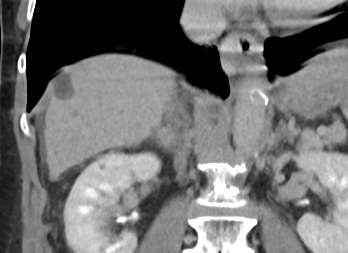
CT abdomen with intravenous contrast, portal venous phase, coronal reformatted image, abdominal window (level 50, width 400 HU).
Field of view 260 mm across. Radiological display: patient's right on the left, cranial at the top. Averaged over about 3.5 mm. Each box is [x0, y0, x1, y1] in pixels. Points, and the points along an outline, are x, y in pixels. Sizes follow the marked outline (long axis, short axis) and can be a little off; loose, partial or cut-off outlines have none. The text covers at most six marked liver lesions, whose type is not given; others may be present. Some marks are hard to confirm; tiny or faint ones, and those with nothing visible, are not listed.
{"findings": "This plane shows a rounded hypoattenuating lesion in the right hepatic lobe, abutting the liver capsule, about 2.0 x 1.7 cm.", "appearance": "It is hypoattenuating to the liver parenchyma by about 75 HU (15 versus 90 HU). It is well circumscribed.", "position": "Its bounding box is [53, 74, 73, 99].", "impression": "Rounded hypoattenuating lesion in the right hepatic lobe, 2.0 cm on this plane."}